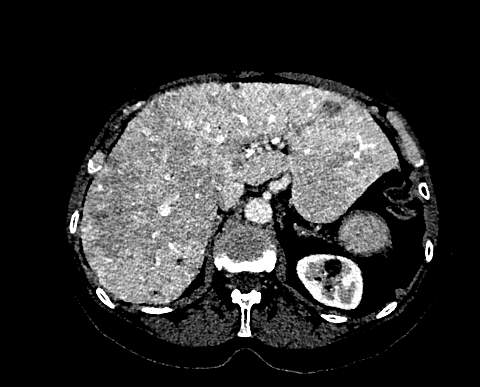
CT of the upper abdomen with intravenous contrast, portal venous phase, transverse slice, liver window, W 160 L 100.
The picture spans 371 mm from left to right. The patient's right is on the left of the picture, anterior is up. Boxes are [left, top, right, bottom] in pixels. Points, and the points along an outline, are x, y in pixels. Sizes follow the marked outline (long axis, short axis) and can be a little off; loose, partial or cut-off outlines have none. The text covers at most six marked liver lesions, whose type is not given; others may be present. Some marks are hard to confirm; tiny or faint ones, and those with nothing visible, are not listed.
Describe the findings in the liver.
At least seven marked liver lesions are seen on this slice. (1) Lobulated faintly hypoattenuating mass lesion, in the right hepatic lobe, at (104, 239). (2) Slightly hypoattenuating lesion, in the left hepatic lobe, at (348, 159). It is larger on the slices above. (3) Hypoattenuating lesion, 15 by 13 mm, in the left lobe, within [321, 101, 340, 117]. (4) Round hypoattenuating lesion, 10 by 9 mm, in the liver, within [232, 158, 243, 170]. (5) Hypoattenuating lesion in the right liver lobe, toward the back, at (181, 262). It is larger on the slices below. (6) Hypoattenuating focal lesion, in the right hepatic lobe, toward the back, at (156, 293).
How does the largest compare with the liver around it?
Lesion 1's attenuation is about 100 HU; the adjacent liver is about 115 HU. It could be a cluster of lesions or two adjacent lesions that have merged.